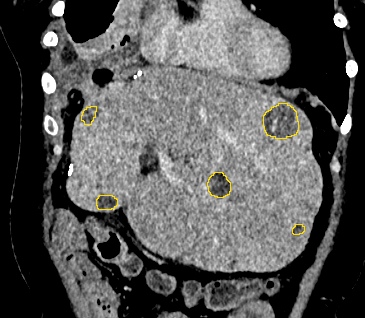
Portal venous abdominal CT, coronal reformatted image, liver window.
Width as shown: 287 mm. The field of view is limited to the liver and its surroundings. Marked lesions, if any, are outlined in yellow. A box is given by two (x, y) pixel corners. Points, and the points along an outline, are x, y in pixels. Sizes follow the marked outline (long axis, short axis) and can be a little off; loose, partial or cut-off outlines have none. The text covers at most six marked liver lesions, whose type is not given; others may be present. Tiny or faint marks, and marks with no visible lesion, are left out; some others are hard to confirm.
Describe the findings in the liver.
Five marked liver lesions are seen on this plane. (1) 28 by 27 mm rounded hypoattenuating lesion in the liver, at (281, 121). (2) 19 by 17 mm rounded hypoattenuating, poorly enhancing lesion in the liver, at (218, 185). (3) Poorly enhancing, hypoattenuating focal lesion, 16 by 10 mm, in the liver, at (104, 202). (4) 15 by 9 mm hypoattenuating lesion in the liver, at (88, 114). (5) Hypoattenuating lesion, 9 by 7 mm, in the liver, at (298, 229).
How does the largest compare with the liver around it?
Lesion 1 is hypoattenuating to the liver parenchyma by about 30 HU (55 versus 85 HU).